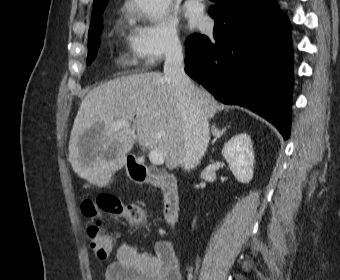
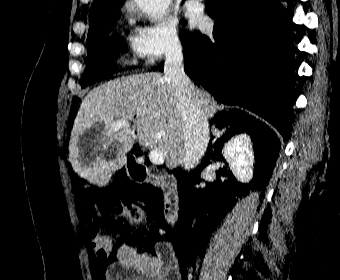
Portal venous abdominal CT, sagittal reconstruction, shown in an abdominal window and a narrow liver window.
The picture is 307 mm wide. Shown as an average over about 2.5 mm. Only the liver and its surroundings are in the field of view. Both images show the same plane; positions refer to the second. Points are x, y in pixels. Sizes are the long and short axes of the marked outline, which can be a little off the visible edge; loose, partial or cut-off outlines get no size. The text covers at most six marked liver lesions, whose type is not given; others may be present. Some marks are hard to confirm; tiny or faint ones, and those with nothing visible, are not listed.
{"findings": "This plane shows a hypoattenuating lesion in the left lobe, about 45 x 40 mm.", "appearance": "Its attenuation is about 30 HU; the adjacent liver is about 80 HU.", "impression": "Hypoattenuating lesion in the left lobe, 4.5 cm on this plane."}